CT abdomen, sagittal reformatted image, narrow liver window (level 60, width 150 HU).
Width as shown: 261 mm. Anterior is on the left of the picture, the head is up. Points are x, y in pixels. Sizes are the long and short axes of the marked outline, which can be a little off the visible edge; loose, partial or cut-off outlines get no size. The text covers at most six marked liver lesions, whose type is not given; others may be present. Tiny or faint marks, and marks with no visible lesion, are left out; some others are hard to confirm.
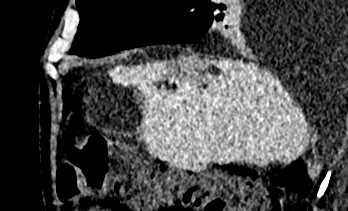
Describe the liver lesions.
This plane shows a hypoattenuating mass lesion in the right hepatic lobe.
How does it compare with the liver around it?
It measures about 70 HU against about 90 HU in the liver around it. It is heterogeneous, ranging from about 25 to 105 HU.
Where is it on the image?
Position: (180, 77).